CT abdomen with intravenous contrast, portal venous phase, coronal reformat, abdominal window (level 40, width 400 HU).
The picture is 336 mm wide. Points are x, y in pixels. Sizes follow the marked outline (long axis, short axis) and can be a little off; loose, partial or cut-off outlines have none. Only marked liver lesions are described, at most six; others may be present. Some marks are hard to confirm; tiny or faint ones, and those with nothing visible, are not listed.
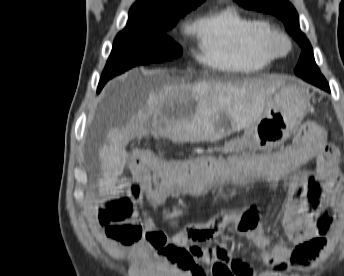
On this image: Two marked liver lesions are seen on this plane. (1) 51 by 37 mm poorly enhancing, hypoattenuating lesion in the left lobe, at (178, 104). (2) Hypoattenuating lesion, 24 by 20 mm, in the left liver lobe, at (221, 121). Lesion 1 measures about 35 HU against about 75 HU in the liver around it.
Impression: Two liver lesions in the left lobe, the largest 5.1 cm on this plane.